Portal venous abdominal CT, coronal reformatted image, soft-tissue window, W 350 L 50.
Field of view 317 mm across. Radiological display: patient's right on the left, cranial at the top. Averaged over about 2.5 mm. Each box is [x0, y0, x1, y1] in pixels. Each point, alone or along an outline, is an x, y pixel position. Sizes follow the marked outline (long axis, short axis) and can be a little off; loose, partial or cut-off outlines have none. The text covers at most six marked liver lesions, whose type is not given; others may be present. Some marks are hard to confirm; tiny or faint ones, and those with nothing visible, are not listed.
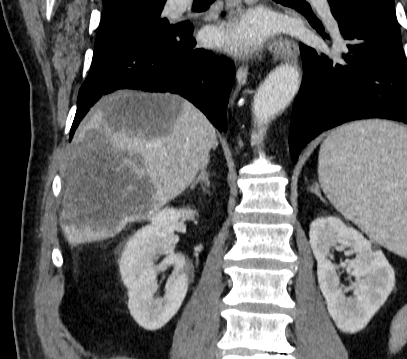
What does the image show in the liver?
There is a hypoattenuating lesion in the right hepatic lobe, abutting the liver capsule, measuring about 135 by 79 mm overall.
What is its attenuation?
It measures about 30 HU against about 95 HU in the liver around it. It could be a cluster of lesions or two adjacent lesions that have merged.
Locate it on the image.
Its outline runs through 129,92 164,92 184,101 182,112 165,136 145,139 120,131 109,132 115,148 142,158 144,170 155,187 153,206 142,217 126,218 114,231 65,226 65,160 88,130 103,126 102,109.